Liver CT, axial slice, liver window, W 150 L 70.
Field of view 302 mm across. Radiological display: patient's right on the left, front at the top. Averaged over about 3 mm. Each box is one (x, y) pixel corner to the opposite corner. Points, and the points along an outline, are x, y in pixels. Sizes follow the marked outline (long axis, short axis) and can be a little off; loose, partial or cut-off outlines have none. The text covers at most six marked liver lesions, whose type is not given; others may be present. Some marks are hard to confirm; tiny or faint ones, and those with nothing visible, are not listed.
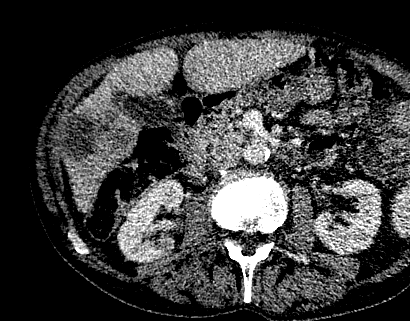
There is a large hypoattenuating lesion in the right lobe. This slice passes near its lower end. It is hypoattenuating to the liver parenchyma by about 30 HU (40 versus 70 HU). Position: (79, 135).